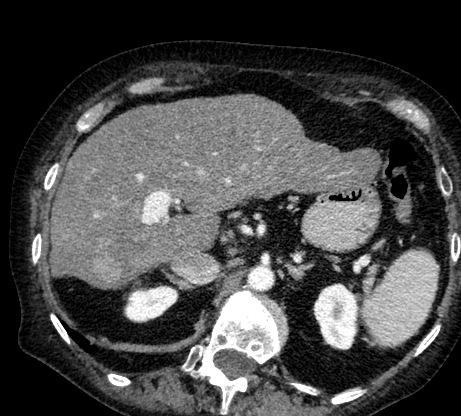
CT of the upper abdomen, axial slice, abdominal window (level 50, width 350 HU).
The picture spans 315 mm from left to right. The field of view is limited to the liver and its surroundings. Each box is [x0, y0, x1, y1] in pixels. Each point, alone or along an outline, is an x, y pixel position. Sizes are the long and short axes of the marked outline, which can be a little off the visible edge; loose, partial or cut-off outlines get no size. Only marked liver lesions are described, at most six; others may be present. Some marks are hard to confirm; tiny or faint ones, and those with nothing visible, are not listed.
Hyperattenuating lesion in the right lobe, posteriorly, about 19 by 19 mm. Its attenuation is about 85 HU; the adjacent liver is about 55 HU. Position: [92, 255, 118, 281].